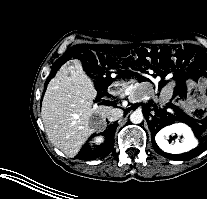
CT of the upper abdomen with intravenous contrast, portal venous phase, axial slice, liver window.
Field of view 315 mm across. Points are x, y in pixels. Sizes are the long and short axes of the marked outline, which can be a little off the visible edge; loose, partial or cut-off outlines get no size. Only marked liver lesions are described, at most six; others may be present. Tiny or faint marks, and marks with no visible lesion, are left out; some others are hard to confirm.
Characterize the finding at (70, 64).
Hypoattenuating lesion in the right hepatic lobe, toward the front. It is hypoattenuating to the liver parenchyma by about 25 HU (85 versus 110 HU).
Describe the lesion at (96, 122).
Hypoattenuating lesion in the right lobe, about 29 x 26 mm. Its attenuation is about 75 HU; the adjacent liver is about 110 HU.
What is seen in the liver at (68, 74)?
Hypoattenuating lesion in the right hepatic lobe, toward the front.